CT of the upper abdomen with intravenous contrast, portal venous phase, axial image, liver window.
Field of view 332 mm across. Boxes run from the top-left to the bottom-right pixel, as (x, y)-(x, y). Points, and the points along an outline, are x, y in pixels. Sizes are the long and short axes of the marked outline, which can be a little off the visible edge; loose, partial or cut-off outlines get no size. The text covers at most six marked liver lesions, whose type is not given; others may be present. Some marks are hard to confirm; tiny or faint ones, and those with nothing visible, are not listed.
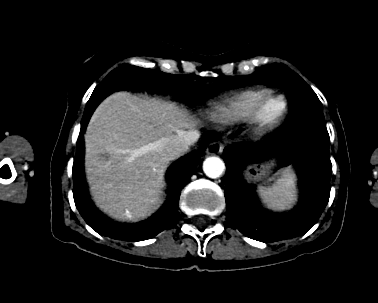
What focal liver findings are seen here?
This slice shows a hypoattenuating lesion in the right liver lobe, about 1.0 x 0.8 cm.
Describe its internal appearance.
It is hypoattenuating to the liver parenchyma by about 30 HU (85 versus 115 HU).
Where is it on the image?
It lies within (99, 152)-(109, 160).